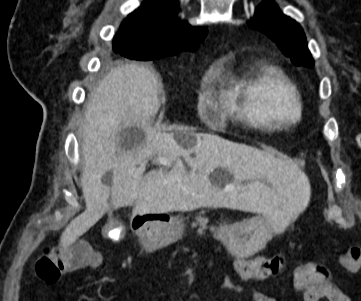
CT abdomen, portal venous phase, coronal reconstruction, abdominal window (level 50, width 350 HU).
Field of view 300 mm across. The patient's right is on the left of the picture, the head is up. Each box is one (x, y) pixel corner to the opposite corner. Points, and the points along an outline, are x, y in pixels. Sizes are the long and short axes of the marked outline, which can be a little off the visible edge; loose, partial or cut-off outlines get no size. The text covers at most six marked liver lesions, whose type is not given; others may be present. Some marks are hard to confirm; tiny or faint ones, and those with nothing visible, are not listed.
Findings: At least four marked liver lesions are seen on this plane. (1) Hypoattenuating focal lesion, 24 by 23 mm, in the liver, within (120, 126) to (144, 151). (2) Rounded hypoattenuating lesion, 21 by 20 mm, in the left hepatic lobe, within (209, 166) to (233, 189). (3) 21 by 17 mm hypoattenuating lesion in the left hepatic lobe, within (174, 128) to (196, 148). (4) Hypoattenuating lesion, 13 by 9 mm, in the liver, within (102, 171) to (112, 186). Lesion 1 is hypoattenuating to the liver parenchyma by about 65 HU (15 versus 80 HU).
Conclusion: Multiple liver lesions, up to 2.4 cm here. All are hypoattenuating to the liver.